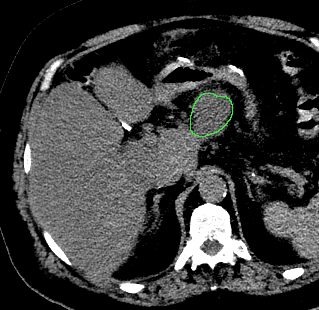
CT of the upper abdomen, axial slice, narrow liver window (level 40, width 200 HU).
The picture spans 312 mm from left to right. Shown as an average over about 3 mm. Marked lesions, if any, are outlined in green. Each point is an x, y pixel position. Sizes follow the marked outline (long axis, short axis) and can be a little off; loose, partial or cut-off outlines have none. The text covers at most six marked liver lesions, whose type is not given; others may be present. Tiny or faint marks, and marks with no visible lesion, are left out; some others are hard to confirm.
FINDINGS: A lesion is seen in the left lobe; it measures about 4.7 x 3.6 cm on this slice.
IMPRESSION: Lesion in the left lobe, 4.7 cm on this slice.